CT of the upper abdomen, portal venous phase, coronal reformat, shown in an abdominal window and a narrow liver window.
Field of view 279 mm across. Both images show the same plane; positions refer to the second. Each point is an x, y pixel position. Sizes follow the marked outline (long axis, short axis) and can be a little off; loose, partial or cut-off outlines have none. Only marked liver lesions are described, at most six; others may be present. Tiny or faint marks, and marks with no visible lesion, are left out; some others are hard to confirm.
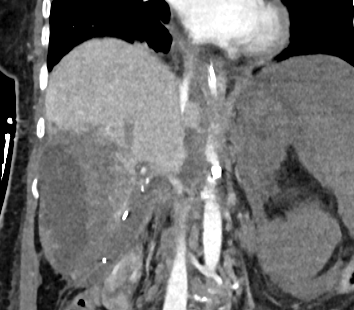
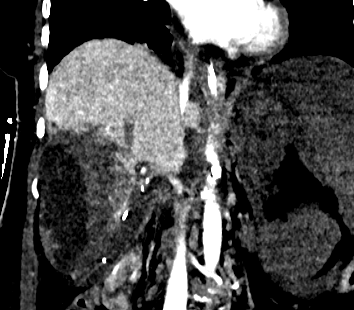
On this image: This plane shows two marked liver lesions. (1) 12.4 x 6.6 cm hypoattenuating lesion in the right lobe, abutting the liver capsule, at (82, 181). (2) Hypoattenuating lesion in the right hepatic lobe, at (130, 126). Lesion 1 measures about 40 HU against about 115 HU in the liver around it. It enhances only in part, measuring from about 15 to 75 HU.
Summary: Multiple liver lesions in the right lobe, up to 12.4 cm here.